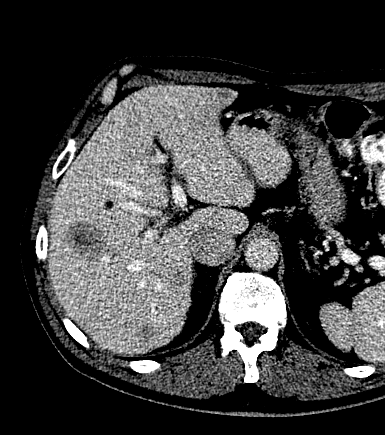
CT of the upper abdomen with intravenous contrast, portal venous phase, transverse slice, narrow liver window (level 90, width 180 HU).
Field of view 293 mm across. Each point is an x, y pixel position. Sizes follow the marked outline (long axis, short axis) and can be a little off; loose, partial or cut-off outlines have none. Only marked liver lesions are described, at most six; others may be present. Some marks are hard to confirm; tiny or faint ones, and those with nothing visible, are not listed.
- Findings: This slice shows at least three marked liver lesions. (1) 31 by 23 mm hypoattenuating lesion in the right lobe, at (85, 238). (2) 11 by 10 mm round hypoattenuating lesion in the right liver lobe, toward the back, at (146, 332). (3) 6 mm hypoattenuating focal lesion in the right liver lobe, at (108, 204). At this size, lesion 3 is too small to characterize.
- Appearance: Lesion 1 measures about 75 HU against about 110 HU in the liver around it.
- Impression: Multiple liver lesions in the right lobe, up to 3.1 cm here. All are hypoattenuating to the liver.